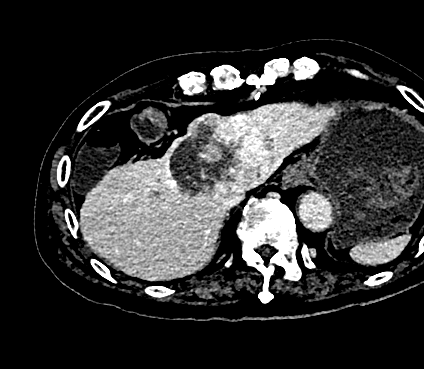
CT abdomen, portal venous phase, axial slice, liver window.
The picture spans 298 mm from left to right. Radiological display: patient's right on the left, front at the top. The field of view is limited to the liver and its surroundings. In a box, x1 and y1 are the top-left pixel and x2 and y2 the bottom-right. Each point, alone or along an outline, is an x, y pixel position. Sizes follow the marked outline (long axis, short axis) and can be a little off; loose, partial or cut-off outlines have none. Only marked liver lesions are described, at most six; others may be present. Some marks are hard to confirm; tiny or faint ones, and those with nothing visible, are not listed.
There is a large mass lesion with heterogeneous contrast enhancement in the liver. It enhances only in part, measuring from about 25 to 145 HU. Location on the image: (199, 162).